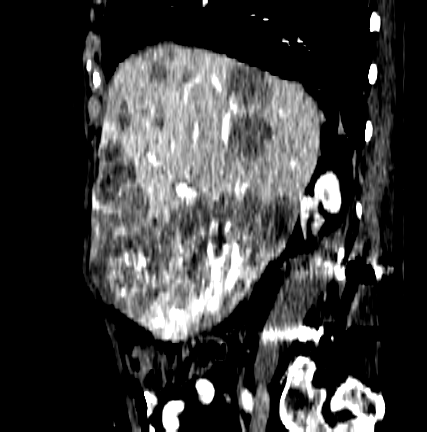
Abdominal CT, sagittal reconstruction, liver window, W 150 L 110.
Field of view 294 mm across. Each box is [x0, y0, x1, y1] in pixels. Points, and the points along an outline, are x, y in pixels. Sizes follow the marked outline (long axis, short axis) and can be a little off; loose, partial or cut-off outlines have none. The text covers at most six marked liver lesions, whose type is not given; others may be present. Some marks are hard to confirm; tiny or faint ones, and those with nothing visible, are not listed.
One marked liver lesion appears as six separate parts on this plane. (1a) Large heterogeneous part, in the liver, subcapsular, at (183, 277). (1b) Hypoattenuating part in the liver, 68 x 34 mm overall, within [223, 65, 272, 160]. (1c) Hypoattenuating part, in the liver, at (163, 65). (1d) Hypoattenuating part in the left liver lobe, at (123, 122). (1e) Hypoattenuating part in the liver, at (159, 122). (1f) Hypoattenuating part, 7 mm, in the liver, within [183, 74, 191, 82]. Part 1a may consist of adjoining lesions. A markedly hyperattenuating focus of over 300 HU lies within it at (234, 268).